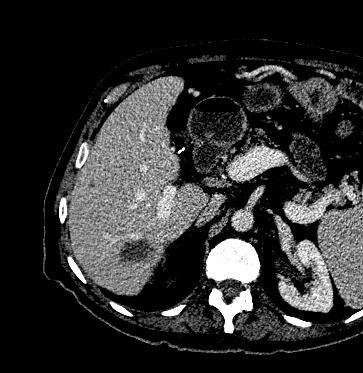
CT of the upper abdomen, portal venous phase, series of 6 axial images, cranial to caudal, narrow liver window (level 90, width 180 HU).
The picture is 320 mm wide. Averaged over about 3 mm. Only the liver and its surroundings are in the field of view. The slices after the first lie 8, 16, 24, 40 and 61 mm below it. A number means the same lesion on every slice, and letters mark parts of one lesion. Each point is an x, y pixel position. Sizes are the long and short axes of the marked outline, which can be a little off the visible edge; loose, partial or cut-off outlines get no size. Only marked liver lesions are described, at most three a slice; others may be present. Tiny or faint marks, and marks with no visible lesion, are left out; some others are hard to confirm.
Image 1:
(1) There is an ovoid poorly enhancing, hypoattenuating focal lesion in the right hepatic lobe, toward the back, measuring about 2.8 x 1.9 cm. It is hypoattenuating to the liver parenchyma by about 55 HU (40 versus 95 HU).
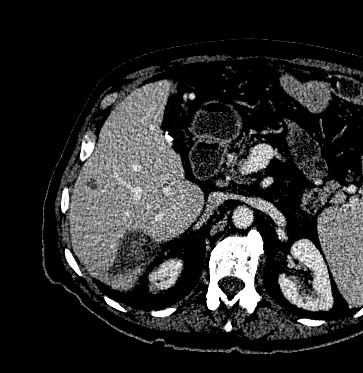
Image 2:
This slice shows two marked liver lesions. (1) Hypoattenuating mass, 4.1 x 3.4 cm, in the right lobe, posteriorly, at (135, 249). (2) 0.9 x 0.7 cm hypoattenuating focal lesion in the right hepatic lobe, at (92, 183). Lesion 1 is hypoattenuating to the liver parenchyma by about 55 HU (35 versus 90 HU). It is well defined.
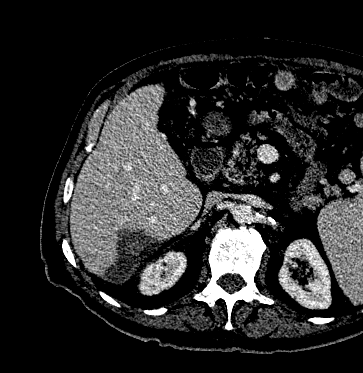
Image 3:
(1) Poorly enhancing, hypoattenuating lesion in the right lobe, toward the back. It measures about 35 HU against about 95 HU in the liver around it. Location on the image: (132, 245).
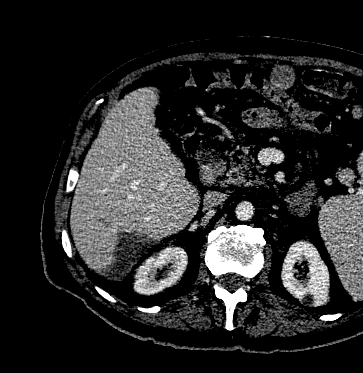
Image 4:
(1) A hypoattenuating lesion is seen in the right lobe, posteriorly, subcapsular; it measures about 4.6 x 3.1 cm on this slice. It is hypoattenuating to the liver parenchyma by about 65 HU (30 versus 95 HU).
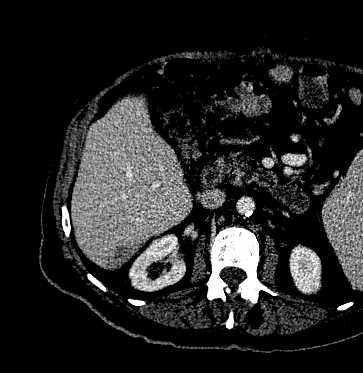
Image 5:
(1) There is a hypoattenuating, poorly enhancing focal lesion in the right hepatic lobe, toward the back. It is larger on the slices above. Its attenuation is about 60 HU; the adjacent liver is about 90 HU. It lies at (122, 253).
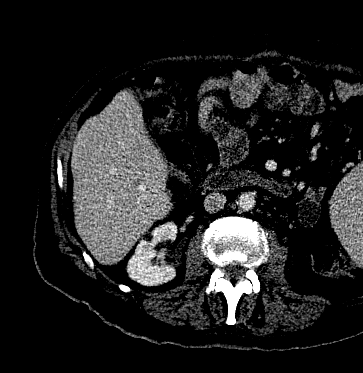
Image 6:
No focal liver lesion is marked on this slice. Liver attenuation is about 95 HU.
IMPRESSION: Two marked liver lesions are seen on these slices in the right lobe.